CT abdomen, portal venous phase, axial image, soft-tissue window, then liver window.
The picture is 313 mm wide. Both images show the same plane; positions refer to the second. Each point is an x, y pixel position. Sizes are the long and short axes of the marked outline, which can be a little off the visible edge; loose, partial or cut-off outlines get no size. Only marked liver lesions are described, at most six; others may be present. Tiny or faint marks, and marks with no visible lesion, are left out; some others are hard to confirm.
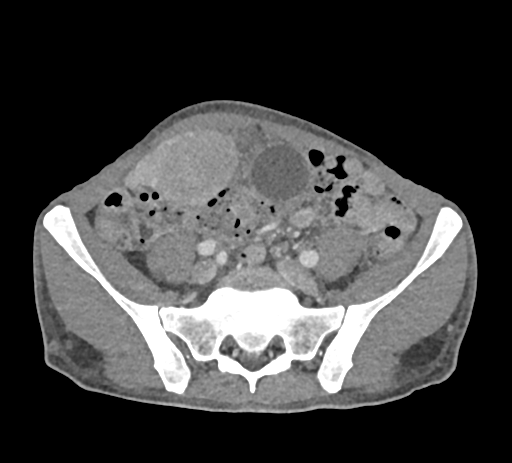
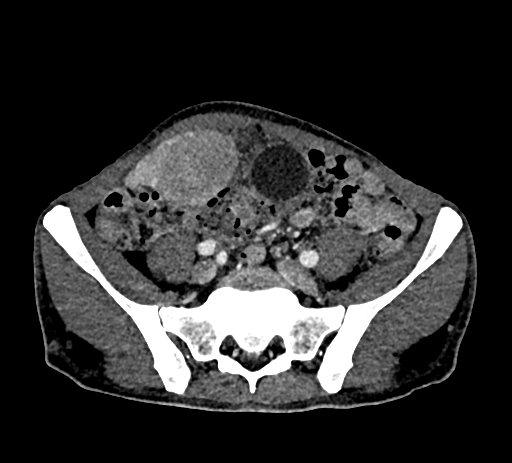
Description: There is an oval lesion in the liver. It is larger on the slices above. Location on the image: (193, 167).
Impression: Oval lesion in the liver.